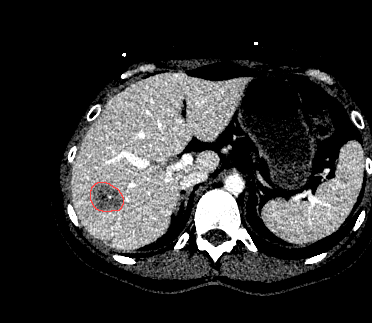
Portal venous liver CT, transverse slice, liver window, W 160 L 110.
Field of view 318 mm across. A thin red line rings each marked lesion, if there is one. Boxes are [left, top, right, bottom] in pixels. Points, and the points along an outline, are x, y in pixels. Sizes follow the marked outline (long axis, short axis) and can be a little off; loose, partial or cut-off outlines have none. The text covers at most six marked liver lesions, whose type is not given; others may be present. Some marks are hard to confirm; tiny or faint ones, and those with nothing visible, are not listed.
On this image: There is a hypoattenuating lesion in the right liver lobe, measuring about 29 x 23 mm. Its attenuation is about 90 HU; the adjacent liver is about 135 HU.
Conclusion: Hypoattenuating lesion in the right liver lobe, 2.9 cm on this slice.